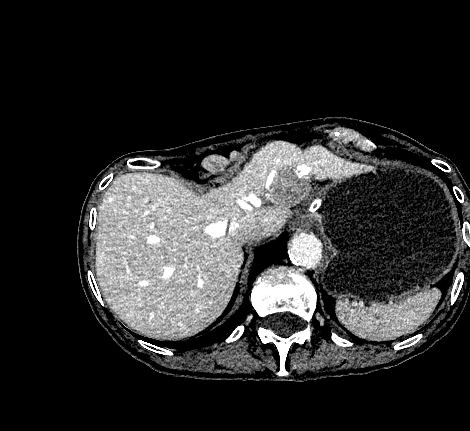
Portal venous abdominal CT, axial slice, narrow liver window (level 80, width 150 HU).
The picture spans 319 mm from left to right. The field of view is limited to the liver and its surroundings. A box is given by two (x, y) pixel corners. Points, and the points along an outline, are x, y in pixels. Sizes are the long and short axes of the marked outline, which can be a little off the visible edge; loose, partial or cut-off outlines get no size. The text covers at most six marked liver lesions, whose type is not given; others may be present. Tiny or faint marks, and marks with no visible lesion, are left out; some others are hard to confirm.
A round hypoattenuating lesion is seen in the liver; it measures about 2.8 x 2.7 cm on this slice. It is hypoattenuating to the liver parenchyma by about 30 HU (85 versus 115 HU). Its bounding box is (270, 166)-(307, 205).